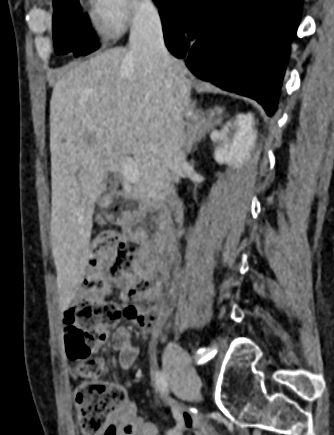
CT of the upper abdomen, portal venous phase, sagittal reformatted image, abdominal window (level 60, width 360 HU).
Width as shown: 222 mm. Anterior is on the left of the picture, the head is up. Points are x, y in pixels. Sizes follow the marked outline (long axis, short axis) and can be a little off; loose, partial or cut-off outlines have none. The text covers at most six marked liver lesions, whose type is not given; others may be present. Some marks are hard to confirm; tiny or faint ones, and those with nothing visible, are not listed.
- Findings: This plane shows a round poorly enhancing, hypoattenuating lesion in the liver, about 11 by 9 mm.
- Appearance: It is hypoattenuating to the liver parenchyma by about 35 HU (60 versus 95 HU).
- Position: (89, 139).
- Impression: Round poorly enhancing, hypoattenuating lesion, 1.1 cm, in the liver.